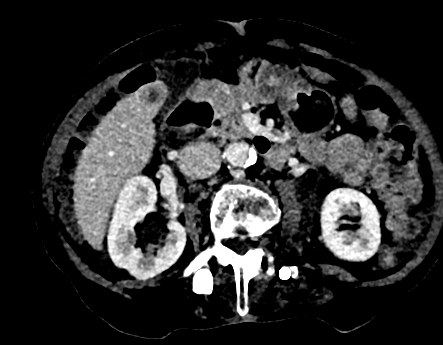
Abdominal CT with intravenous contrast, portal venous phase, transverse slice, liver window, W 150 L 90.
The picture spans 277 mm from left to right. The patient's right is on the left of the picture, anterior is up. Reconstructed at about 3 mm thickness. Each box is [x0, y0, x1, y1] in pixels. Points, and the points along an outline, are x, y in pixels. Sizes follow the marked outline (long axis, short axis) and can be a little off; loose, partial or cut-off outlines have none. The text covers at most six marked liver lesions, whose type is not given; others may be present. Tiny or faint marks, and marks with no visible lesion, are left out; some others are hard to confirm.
{"findings": "Hypoattenuating lesion in the liver, subcapsular, about 1.6 x 1.2 cm.", "appearance": "Its attenuation is about 70 HU; the adjacent liver is about 105 HU.", "position": "[141, 85, 164, 102].", "impression": "Hypoattenuating lesion, 1.6 cm, in the liver."}